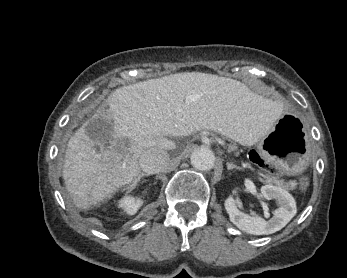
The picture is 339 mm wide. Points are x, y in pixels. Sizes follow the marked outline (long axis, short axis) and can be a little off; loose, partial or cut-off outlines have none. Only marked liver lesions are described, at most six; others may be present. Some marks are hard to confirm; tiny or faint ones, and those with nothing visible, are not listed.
CT abdomen, portal venous phase, axial slice, abdominal window (level 50, width 400 HU).
On this image: Hypoattenuating, poorly enhancing lesion mostly in the right hepatic lobe. It measures about 45 HU against about 105 HU in the liver around it. It could be a cluster of lesions or two adjacent lesions that have merged. It lies at (100, 129).
Impression: Hypoattenuating, poorly enhancing lesion mostly in the right hepatic lobe on this slice.